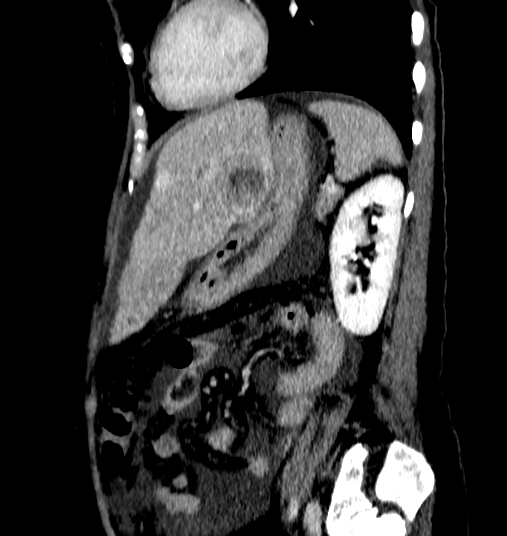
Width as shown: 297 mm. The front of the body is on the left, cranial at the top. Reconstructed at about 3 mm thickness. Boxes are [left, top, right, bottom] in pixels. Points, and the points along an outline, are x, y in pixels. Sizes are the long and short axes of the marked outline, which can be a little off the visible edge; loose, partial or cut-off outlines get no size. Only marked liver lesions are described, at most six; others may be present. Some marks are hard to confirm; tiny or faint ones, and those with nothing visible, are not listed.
CT of the liver with intravenous contrast, portal venous phase, sagittal reformatted image, liver window, W 200 L 80.
Findings: Two focal liver lesions are marked on this plane. (1) Hypoattenuating lesion, mostly in the left hepatic lobe, at (246, 182). (2) 5 mm hypoattenuating lesion in the left lobe, within [197, 169, 203, 176]. Lesion 2 is too small to characterize. Lesion 1's attenuation is about 60 HU; the adjacent liver is about 95 HU. It enhances only in part, measuring from about 35 to 90 HU.
Impression: Multiple liver lesions in the left lobe.